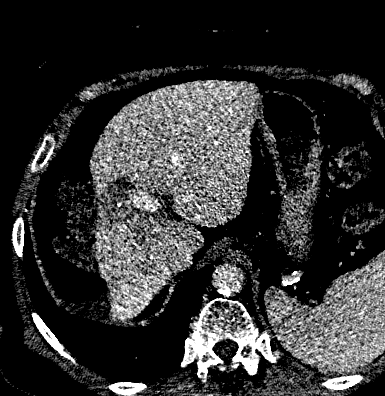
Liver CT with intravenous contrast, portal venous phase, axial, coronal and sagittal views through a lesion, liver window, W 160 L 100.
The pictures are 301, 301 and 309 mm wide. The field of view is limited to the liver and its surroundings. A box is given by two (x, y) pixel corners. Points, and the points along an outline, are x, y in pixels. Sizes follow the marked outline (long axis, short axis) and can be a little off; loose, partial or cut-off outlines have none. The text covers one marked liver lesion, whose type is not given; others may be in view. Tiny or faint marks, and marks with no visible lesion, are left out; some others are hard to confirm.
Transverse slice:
Hypoattenuating lesion in the liver. Its attenuation is about 65 HU; the adjacent liver is about 100 HU. It is partially enhancing, ranging from about 25 to 110 HU. Position: (115, 202).
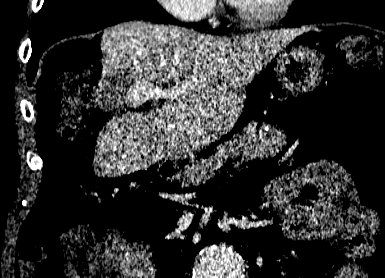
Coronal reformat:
3.7 x 2.4 cm. Position: (99, 69)-(135, 110).
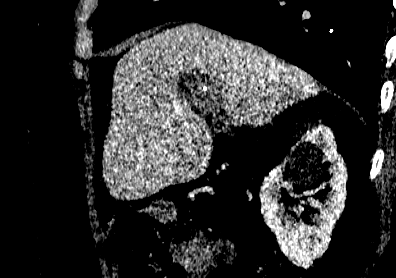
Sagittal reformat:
4.0 x 3.0 cm. Location on the image: (178, 68)-(221, 112).
IMPRESSION: Hypoattenuating lesion in the liver.